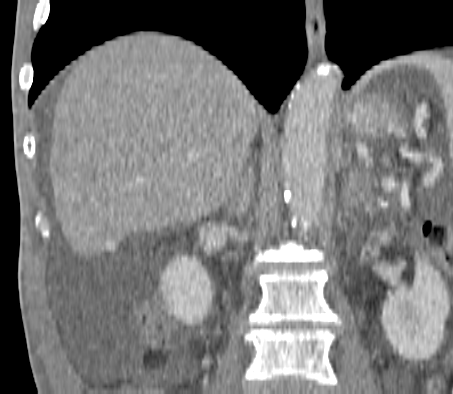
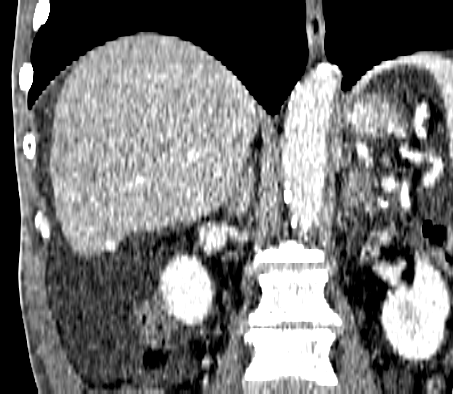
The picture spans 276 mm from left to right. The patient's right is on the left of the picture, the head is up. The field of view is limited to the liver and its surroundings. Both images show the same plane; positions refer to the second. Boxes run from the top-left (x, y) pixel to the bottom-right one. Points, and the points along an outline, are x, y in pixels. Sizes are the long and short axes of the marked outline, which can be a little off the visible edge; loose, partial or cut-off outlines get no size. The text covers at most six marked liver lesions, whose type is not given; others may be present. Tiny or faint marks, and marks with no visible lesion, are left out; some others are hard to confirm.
Liver CT with intravenous contrast, portal venous phase, coronal reformatted image, shown in an abdominal window and a narrow liver window.
Description: A slightly hyperattenuating lesion is seen in the right liver lobe. It measures about 90 HU against about 75 HU in the liver around it. Position: (164, 41).
Summary: Slightly hyperattenuating lesion in the right liver lobe on this plane.